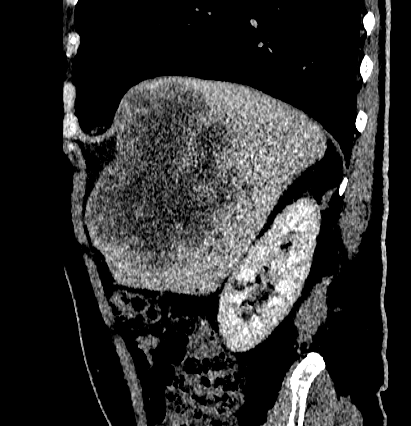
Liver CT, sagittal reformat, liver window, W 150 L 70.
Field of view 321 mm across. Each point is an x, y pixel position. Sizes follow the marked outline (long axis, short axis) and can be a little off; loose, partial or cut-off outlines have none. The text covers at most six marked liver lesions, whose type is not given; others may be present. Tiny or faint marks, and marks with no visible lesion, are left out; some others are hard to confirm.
FINDINGS: A large hypoattenuating mass lesion is seen mainly in the right lobe. Its attenuation is about 40 HU; the adjacent liver is about 75 HU. Location on the image: (175, 179).
IMPRESSION: Large hypoattenuating mass lesion mainly in the right lobe.